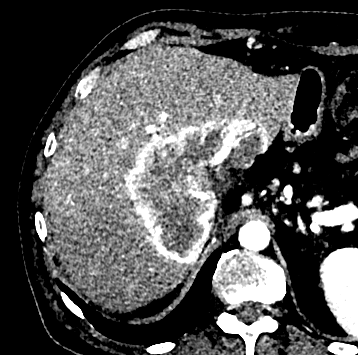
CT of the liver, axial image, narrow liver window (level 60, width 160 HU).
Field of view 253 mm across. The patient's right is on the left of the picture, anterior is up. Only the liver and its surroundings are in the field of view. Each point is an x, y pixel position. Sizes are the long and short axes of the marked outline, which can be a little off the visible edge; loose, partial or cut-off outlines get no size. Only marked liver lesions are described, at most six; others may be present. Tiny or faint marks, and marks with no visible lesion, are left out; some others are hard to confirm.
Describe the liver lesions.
Large lesion in the liver.
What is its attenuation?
It is heterogeneous, ranging from about 25 to 110 HU. Its outline is notched, as when neighboring lesions touch.
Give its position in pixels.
Location on the image: (203, 161).